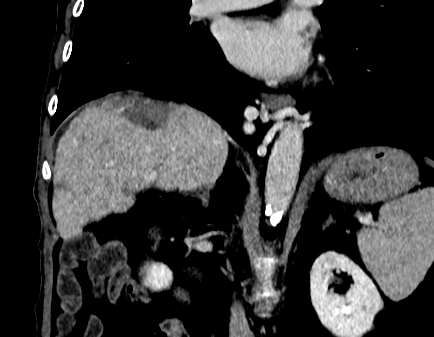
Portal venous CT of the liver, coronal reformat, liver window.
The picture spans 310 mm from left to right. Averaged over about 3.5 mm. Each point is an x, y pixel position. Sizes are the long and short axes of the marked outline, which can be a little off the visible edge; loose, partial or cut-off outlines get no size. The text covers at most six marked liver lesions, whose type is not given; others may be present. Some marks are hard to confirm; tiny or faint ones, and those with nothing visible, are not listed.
Poorly enhancing, hypoattenuating mass in the right liver lobe. Its attenuation is about 55 HU; the adjacent liver is about 90 HU. It may consist of adjoining lesions. Location on the image: (155, 115).